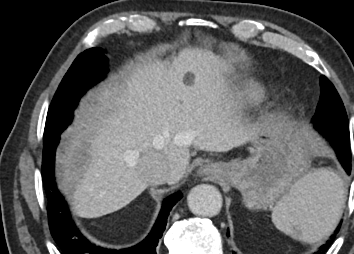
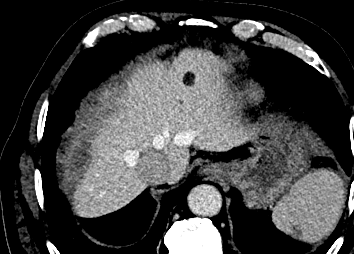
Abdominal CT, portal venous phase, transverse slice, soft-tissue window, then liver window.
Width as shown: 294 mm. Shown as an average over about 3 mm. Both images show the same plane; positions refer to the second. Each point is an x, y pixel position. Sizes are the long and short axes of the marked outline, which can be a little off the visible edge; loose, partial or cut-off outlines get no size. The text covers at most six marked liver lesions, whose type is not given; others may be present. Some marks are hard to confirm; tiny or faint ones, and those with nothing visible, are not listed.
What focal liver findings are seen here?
A rounded hypoattenuating lesion is seen in the left liver lobe; it measures about 11 by 10 mm on this slice.
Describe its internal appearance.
Its attenuation is about 5 HU; the adjacent liver is about 105 HU. Its margin is well defined.
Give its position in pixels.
It lies at (189, 78).